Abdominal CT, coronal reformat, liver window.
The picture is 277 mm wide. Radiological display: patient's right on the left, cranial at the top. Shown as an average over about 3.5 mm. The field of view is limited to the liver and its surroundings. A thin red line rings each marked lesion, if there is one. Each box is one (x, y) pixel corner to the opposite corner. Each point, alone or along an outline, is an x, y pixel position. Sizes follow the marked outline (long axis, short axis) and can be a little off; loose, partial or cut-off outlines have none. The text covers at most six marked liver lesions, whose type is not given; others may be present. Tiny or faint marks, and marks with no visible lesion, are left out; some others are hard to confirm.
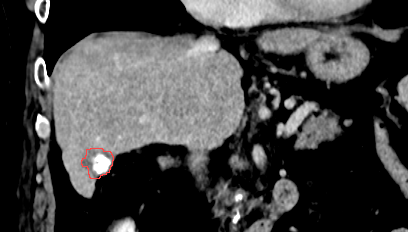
This plane shows a hyperattenuating lesion in the right lobe, subcapsular, about 2.1 x 1.9 cm. It measures about 165 HU against about 100 HU in the liver around it. It contains markedly hyperattenuating material (over 300 HU) at (103, 162).